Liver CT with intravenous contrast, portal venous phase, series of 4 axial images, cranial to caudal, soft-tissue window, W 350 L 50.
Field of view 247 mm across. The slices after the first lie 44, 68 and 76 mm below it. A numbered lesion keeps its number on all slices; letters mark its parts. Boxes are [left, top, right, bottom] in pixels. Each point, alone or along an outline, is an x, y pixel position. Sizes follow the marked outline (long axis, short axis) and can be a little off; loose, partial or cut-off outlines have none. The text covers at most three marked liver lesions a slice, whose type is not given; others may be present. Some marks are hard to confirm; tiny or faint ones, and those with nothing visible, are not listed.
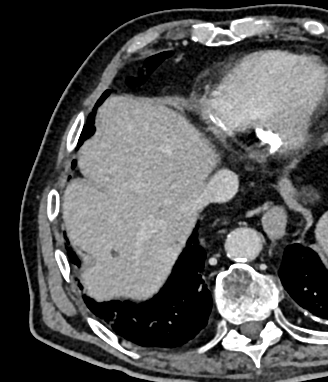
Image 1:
(1) There is a hypoattenuating lesion in the right liver lobe, measuring about 0.6 cm. At this size it is too small to characterize. It lies within [111, 250, 118, 256].
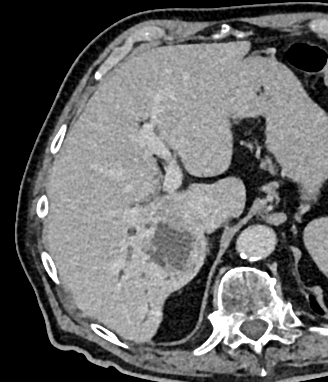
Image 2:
(2) A lobulated hypoattenuating lesion is seen mostly in the right hepatic lobe. Its attenuation is about 40 HU; the adjacent liver is about 110 HU. It enhances only in part, measuring from about 15 to 105 HU. It lies at (173, 245).
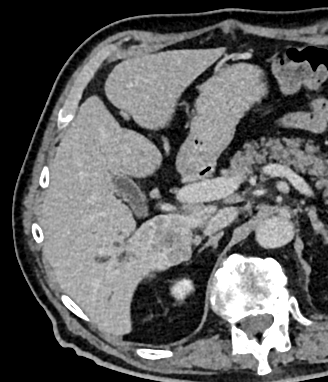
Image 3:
(2) This slice shows a hypoattenuating mass lesion in the right liver lobe. This slice passes near its lower end. It measures about 80 HU against about 105 HU in the liver around it. It shows heterogeneous contrast enhancement, from about 50 to 110 HU. It lies at (168, 240).
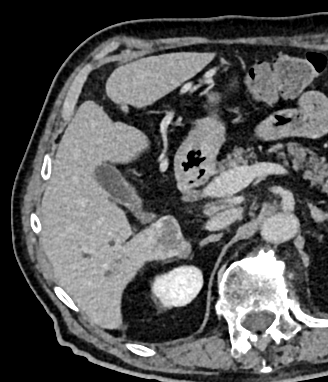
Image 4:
(2) An ovoid hypoattenuating lesion is seen in the right liver lobe, abutting the liver capsule. It is larger on the slices above. It is hypoattenuating to the liver parenchyma by about 35 HU (65 versus 100 HU). It shows heterogeneous contrast enhancement, from about 45 to 105 HU. Position: (168, 240).
Conclusion: These slices show two marked liver lesions in the right lobe.